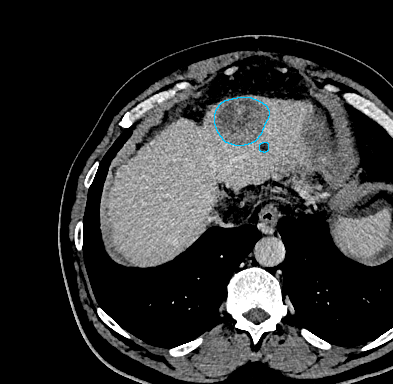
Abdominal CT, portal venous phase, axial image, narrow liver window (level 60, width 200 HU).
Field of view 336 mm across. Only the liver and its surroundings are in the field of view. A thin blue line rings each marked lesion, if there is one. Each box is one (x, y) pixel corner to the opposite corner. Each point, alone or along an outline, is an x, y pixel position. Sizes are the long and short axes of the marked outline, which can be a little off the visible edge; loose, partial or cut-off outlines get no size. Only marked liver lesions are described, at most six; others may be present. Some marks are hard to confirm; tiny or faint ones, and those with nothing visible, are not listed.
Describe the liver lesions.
This slice shows two marked liver lesions. (1) 47 by 40 mm round poorly enhancing, hypoattenuating lesion in the left hepatic lobe, at (240, 121). (2) 8 mm hypoattenuating lesion in the left lobe, at (263, 147). At this size, lesion 2 is too small to characterize.
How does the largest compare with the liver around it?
Lesion 1's attenuation is about 45 HU; the adjacent liver is about 85 HU.